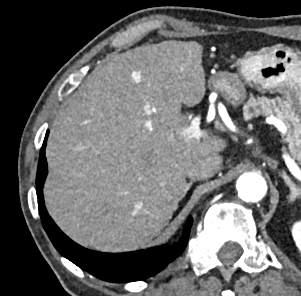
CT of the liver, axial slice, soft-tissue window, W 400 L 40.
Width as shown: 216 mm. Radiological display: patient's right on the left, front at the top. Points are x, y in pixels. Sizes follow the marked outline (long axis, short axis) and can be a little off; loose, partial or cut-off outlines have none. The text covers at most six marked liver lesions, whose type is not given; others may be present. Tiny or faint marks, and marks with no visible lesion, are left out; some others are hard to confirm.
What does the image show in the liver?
This slice shows a hyperattenuating lesion in the liver, about 0.9 cm. It is too small to characterize.
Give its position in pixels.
It lies at (136, 75).